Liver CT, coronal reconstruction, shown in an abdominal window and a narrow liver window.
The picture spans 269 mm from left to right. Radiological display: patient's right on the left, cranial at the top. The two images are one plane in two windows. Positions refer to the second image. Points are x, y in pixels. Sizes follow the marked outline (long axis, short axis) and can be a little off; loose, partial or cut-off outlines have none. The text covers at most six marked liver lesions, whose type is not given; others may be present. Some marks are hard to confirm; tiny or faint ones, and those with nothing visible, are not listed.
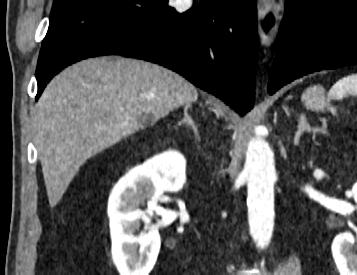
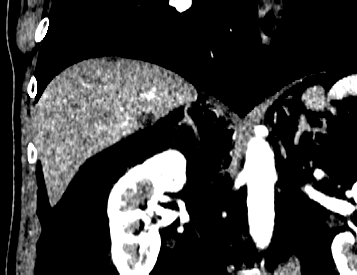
- Findings: Rounded hypoattenuating focal lesion in the right lobe, about 15 x 12 mm.
- Appearance: It is hypoattenuating to the liver parenchyma by about 65 HU (15 versus 80 HU). It is well circumscribed.
- Impression: Rounded hypoattenuating focal lesion in the right lobe, up to 1.5 cm here.